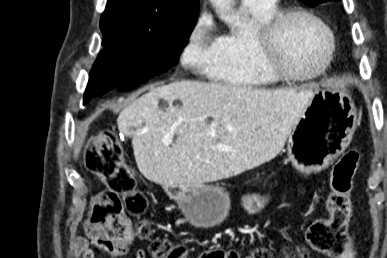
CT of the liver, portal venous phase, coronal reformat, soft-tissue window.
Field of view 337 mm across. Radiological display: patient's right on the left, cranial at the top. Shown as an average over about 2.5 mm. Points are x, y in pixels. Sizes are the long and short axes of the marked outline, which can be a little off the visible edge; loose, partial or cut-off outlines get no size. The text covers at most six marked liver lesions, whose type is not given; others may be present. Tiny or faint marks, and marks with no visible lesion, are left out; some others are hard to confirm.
On this image: This plane shows at least three marked liver lesions. (1) 1.1 x 0.9 cm rounded hypoattenuating lesion in the liver, at (162, 103). (2) Hypoattenuating lesion, 0.8 cm, in the liver, at (176, 103). (3) Hypoattenuating focal lesion, 0.8 cm, in the liver, at (209, 119). At this size, lesions 2 and 3 are too small to characterize. Lesion 1 measures about 10 HU against about 140 HU in the liver around it. Its margin is well defined.
Conclusion: Multiple liver lesions, up to 1.1 cm here. All are hypoattenuating to the liver.